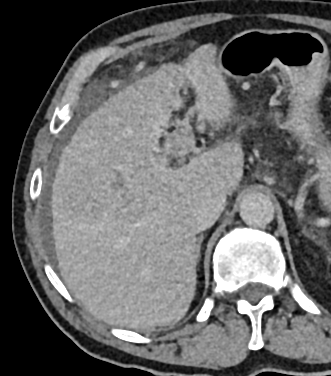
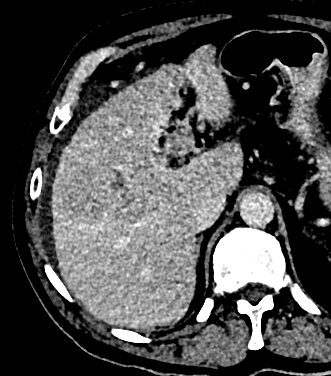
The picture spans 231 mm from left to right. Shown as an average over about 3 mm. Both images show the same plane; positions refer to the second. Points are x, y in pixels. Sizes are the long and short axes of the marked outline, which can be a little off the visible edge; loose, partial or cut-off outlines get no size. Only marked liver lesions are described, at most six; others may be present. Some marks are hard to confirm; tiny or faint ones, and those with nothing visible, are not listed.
CT of the upper abdomen, portal venous phase, transverse slice, shown in an abdominal window and a narrow liver window.
Findings: This slice shows a lobulated lesion with heterogeneous enhancement in the right hepatic lobe. It is larger on the slices above. It may consist of adjoining lesions. Location on the image: (83, 200).
Summary: Lobulated lesion with heterogeneous enhancement in the right hepatic lobe on this slice.